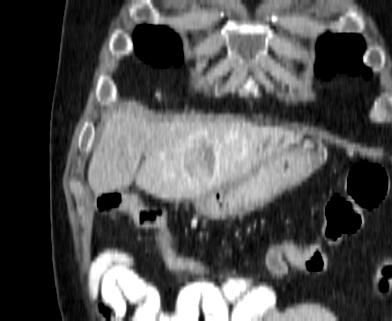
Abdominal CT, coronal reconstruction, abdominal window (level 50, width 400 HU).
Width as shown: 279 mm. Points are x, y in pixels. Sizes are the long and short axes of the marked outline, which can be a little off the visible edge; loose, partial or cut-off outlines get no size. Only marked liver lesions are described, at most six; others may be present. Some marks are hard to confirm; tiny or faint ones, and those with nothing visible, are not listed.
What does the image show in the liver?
There is a lesion in the left lobe, measuring about 2.7 x 2.1 cm.
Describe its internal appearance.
Its attenuation is heterogeneous, from about 70 to 145 HU.